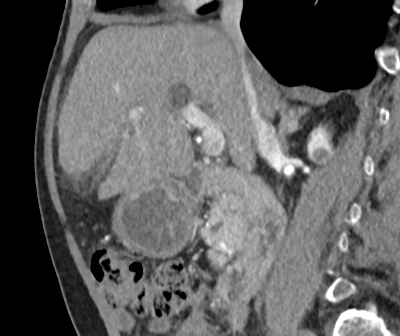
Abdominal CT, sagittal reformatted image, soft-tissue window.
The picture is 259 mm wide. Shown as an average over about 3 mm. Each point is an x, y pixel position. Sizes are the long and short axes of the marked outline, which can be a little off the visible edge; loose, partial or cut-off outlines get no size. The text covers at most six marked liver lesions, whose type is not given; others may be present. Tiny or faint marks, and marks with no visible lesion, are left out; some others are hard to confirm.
Description: Two marked liver lesions are seen on this plane. (1) 18 by 15 mm round hypoattenuating lesion in the liver, at (179, 95). (2) Hypoattenuating lesion, in the liver, at (206, 105). Only its margin lies in this plane. Lesion 1's attenuation is about 10 HU; the adjacent liver is about 65 HU.
Summary: Two liver lesions, the largest 1.8 cm on this plane.